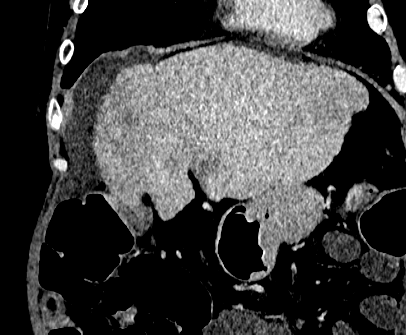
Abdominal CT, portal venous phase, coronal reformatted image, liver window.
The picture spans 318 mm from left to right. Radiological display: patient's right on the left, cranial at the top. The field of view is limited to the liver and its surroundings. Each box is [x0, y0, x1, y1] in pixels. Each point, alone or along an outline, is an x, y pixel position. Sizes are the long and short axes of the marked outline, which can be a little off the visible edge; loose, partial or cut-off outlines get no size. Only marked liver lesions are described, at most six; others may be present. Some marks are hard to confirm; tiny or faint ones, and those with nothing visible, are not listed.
One marked liver lesion appears as at least two separate parts on this plane. (1a) Hypoattenuating part, in the left lobe, at (204, 165). (1b) Hypoattenuating part, in the left hepatic lobe, at (173, 162). Part 1a is hypoattenuating to the liver parenchyma by about 25 HU (50 versus 75 HU).